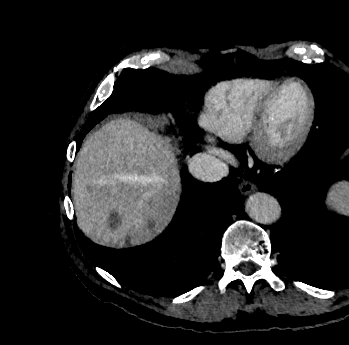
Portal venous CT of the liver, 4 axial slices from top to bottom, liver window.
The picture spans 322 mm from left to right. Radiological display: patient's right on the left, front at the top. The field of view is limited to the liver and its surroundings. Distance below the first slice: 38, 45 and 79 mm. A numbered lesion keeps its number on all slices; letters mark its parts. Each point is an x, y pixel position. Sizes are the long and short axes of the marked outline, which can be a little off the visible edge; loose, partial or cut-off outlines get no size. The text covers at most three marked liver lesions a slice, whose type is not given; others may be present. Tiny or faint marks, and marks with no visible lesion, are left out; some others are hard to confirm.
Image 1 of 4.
This slice shows at least two marked liver lesions. (1) 1.7 x 1.4 cm hypoattenuating lesion in the right hepatic lobe, toward the back, at (114, 221). (2) Hypoattenuating lesion, 0.8 cm, in the right hepatic lobe, posteriorly, at (150, 224). Lesion 1 is hypoattenuating to the liver parenchyma by about 40 HU (65 versus 105 HU).
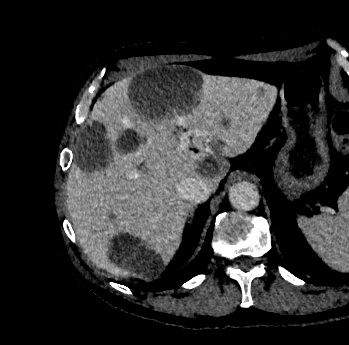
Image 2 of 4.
This slice shows seven marked liver lesions. (3) 7.1 x 5.1 cm poorly enhancing, hypoattenuating lesion in the liver, at (162, 92). (4) Lobulated hypoattenuating, poorly enhancing mass, 6.5 x 4.5 cm overall, in the right liver lobe, at (93, 150). (5) Oval hypoattenuating lesion, 5.6 x 3.2 cm, in the right lobe, posteriorly, subcapsular, at (125, 251). Lesion 3 is hypoattenuating to the liver parenchyma by about 60 HU (45 versus 105 HU).
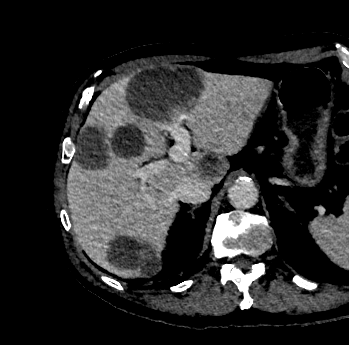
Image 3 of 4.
Four marked liver lesions are seen on this slice. (3) Ovoid hypoattenuating, poorly enhancing lesion, 7.4 x 5.5 cm, in the liver, at (158, 92). (4) Lobulated hypoattenuating, poorly enhancing mass lesion in the right liver lobe, 6.8 x 4.2 cm overall, at (93, 147). (5) 5.2 x 3.3 cm oval poorly enhancing, hypoattenuating mass in the right lobe, toward the back, at (126, 253). Lesion 3 measures about 40 HU against about 105 HU in the liver around it.
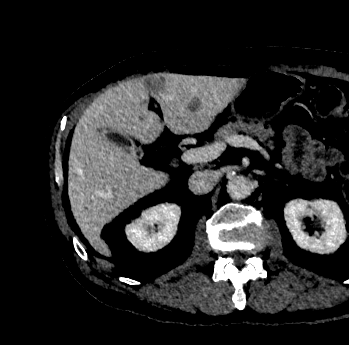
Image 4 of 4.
Two focal liver lesions are marked on this slice. (3) Rounded hypoattenuating focal lesion in the liver, at (155, 85). This slice passes near its lower end. (6) 1.3 x 1.1 cm hypoattenuating focal lesion in the left liver lobe, at (195, 104). Lesion 3 measures about 75 HU against about 105 HU in the liver around it.
Summary: More than 15 liver lesions are marked in the scan in both lobes. The largest is 8.9 x 5.6 x 7.1 cm in extent (transverse x anteroposterior x craniocaudal), about 120 mL.